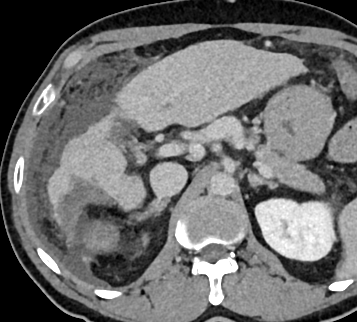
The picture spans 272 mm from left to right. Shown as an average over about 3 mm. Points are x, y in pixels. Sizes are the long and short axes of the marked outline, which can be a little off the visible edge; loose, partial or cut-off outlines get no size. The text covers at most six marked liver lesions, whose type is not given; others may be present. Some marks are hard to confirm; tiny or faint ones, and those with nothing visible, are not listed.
CT abdomen with intravenous contrast, portal venous phase, axial image, abdominal window (level 50, width 350 HU).
A hypoattenuating lesion is seen in the right liver lobe, toward the back, subcapsular. Position: (90, 219).